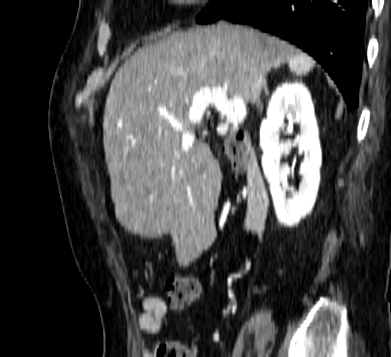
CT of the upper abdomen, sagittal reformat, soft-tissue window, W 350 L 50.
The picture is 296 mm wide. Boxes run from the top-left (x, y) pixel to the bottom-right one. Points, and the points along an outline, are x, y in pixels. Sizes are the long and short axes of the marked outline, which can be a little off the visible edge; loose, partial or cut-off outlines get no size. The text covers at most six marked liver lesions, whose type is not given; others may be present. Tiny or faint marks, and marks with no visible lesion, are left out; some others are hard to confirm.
Description: Hyperattenuating focal lesion in the right liver lobe, about 19 by 16 mm. It is hyperattenuating to the liver parenchyma by about 65 HU (145 versus 80 HU). Location on the image: (290, 52) to (311, 74).
Conclusion: Hyperattenuating focal lesion in the right liver lobe, 1.9 cm on this plane.